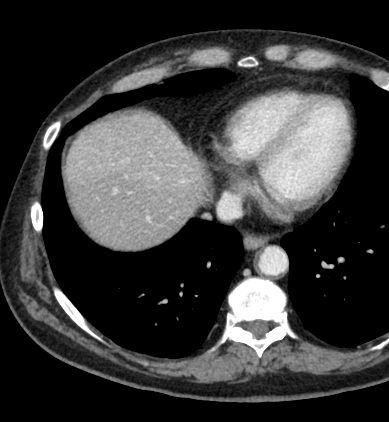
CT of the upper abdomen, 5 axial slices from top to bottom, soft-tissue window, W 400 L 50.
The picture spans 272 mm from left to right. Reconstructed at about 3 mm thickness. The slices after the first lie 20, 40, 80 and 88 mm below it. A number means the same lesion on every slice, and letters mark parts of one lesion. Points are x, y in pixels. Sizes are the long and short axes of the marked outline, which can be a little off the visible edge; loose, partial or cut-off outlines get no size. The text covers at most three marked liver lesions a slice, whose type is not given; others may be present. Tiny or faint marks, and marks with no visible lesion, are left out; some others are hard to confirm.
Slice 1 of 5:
No focal liver lesion is marked on this slice. The liver measures about 110 HU.
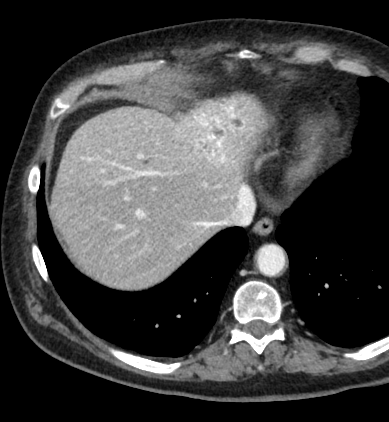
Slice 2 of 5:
(1) There is a hypoattenuating lesion in the left hepatic lobe, measuring about 6 mm. At this size it is too small to characterize. It lies at (236, 122).
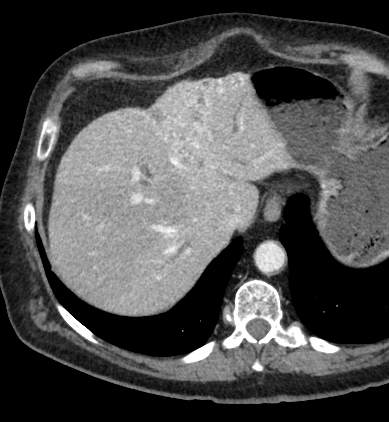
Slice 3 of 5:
(2) Hypoattenuating focal lesion in the liver, about 5 mm. Location on the image: (199, 162).
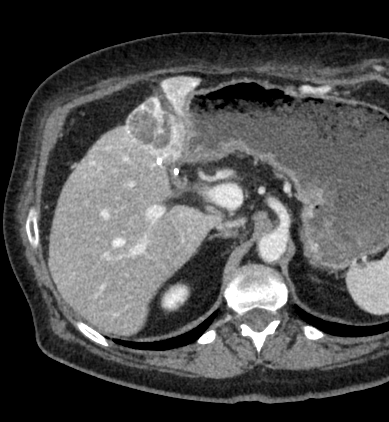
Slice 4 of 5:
(3) Hypoattenuating mass in the liver, subcapsular, about 33 by 28 mm. It is hypoattenuating to the liver parenchyma by about 55 HU (70 versus 125 HU). It is heterogeneous, ranging from about 40 to 150 HU.
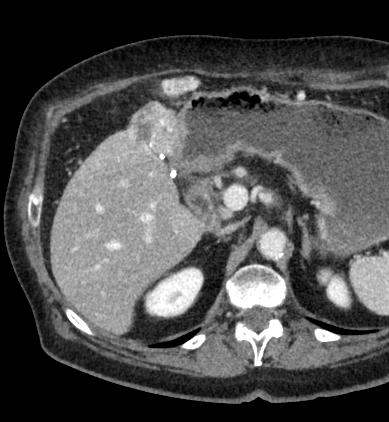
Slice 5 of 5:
(3) A lobulated heterogeneous lesion is seen in the liver. It is heterogeneous, ranging from about 50 to 160 HU. Its outline is notched, as when neighboring lesions touch. Position: (144, 124).
Impression: These slices show three marked liver lesions.